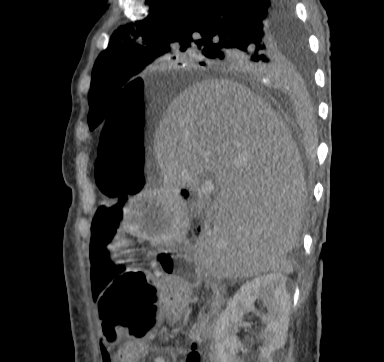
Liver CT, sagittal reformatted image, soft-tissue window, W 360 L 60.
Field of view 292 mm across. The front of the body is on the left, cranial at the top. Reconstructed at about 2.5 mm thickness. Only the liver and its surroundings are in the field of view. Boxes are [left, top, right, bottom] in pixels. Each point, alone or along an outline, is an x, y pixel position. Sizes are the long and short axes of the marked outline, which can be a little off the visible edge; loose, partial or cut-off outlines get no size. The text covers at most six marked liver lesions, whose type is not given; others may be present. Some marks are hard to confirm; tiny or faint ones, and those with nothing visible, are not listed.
- Findings: Hypoattenuating lesion mostly in the right hepatic lobe, about 34 by 29 mm.
- Appearance: It measures about 40 HU against about 70 HU in the liver around it.
- Position: Its bounding box is [129, 196, 172, 236].
- Impression: Hypoattenuating lesion, 3.4 cm, mostly in the right hepatic lobe.